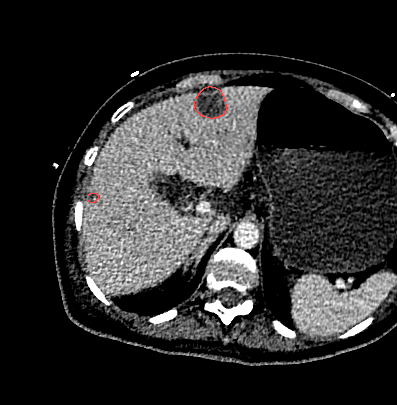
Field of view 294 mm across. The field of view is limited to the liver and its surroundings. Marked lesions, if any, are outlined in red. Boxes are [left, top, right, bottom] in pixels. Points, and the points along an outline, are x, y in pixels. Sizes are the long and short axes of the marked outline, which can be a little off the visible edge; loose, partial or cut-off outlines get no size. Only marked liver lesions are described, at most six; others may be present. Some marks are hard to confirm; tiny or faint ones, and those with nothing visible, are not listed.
CT of the upper abdomen, portal venous phase, axial slice, narrow liver window (level 80, width 180 HU).
This slice shows two marked liver lesions. (1) Rounded hypoattenuating focal lesion, 23 by 22 mm, in the left hepatic lobe, at (210, 103). (2) Hypoattenuating lesion, 8 by 6 mm, in the right hepatic lobe, at (92, 197). Lesion 2 is too small to characterize. Lesion 1's attenuation is about 35 HU; the adjacent liver is about 95 HU. Its margin is well defined.